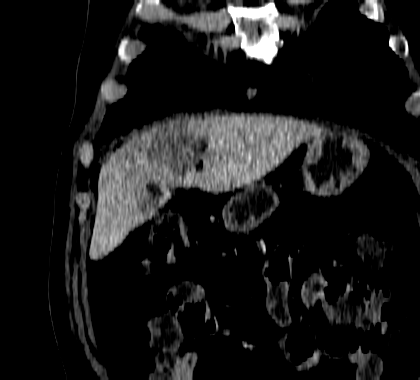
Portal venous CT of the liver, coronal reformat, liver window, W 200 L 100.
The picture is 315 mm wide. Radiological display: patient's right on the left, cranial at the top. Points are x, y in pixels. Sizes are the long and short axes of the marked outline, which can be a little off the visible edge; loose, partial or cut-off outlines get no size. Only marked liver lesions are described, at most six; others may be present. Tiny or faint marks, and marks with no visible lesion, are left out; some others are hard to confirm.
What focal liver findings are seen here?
This plane shows two marked areas that join into one lesion outside it. (1a) Hypoattenuating part in the liver, subcapsular, at (176, 144). (1b) Hypoattenuating part in the liver, at (145, 205).
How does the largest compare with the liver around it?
Part 1a measures about 70 HU against about 95 HU in the liver around it.